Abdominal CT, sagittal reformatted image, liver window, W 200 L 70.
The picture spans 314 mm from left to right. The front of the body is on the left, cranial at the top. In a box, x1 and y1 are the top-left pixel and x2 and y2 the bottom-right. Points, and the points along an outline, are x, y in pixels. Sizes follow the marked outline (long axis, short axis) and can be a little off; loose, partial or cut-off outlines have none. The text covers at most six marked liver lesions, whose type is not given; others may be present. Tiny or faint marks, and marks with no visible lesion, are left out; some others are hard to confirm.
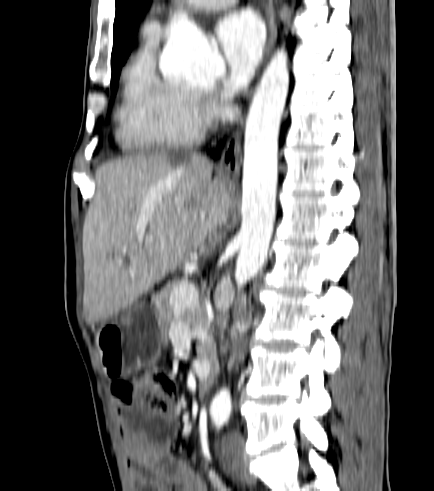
Findings: Two focal liver lesions are marked on this plane. (1) Hypoattenuating lesion, in the left hepatic lobe, at (177, 156). (2) Hypoattenuating lesion in the left hepatic lobe, at (192, 203). Lesion 1 is hypoattenuating to the liver parenchyma by about 40 HU (50 versus 90 HU).
Impression: Two liver lesions in the left lobe on this plane.